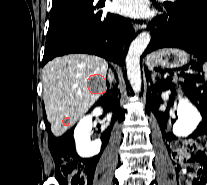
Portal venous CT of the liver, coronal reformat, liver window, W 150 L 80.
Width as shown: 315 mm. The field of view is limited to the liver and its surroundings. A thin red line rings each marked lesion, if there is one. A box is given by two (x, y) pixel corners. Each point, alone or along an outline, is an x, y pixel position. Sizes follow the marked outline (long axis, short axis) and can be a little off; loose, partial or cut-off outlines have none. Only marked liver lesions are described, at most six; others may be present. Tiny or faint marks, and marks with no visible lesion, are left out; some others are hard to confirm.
On this image: Two marked liver lesions are seen on this plane. (1) 30 by 27 mm hypoattenuating mass lesion in the right hepatic lobe, at (96, 84). (2) 10 by 9 mm round hypoattenuating focal lesion in the right lobe, at (66, 121). Lesion 1's attenuation is about 75 HU; the adjacent liver is about 110 HU.
Conclusion: Multiple liver lesions in the right lobe, up to 3.0 cm here.